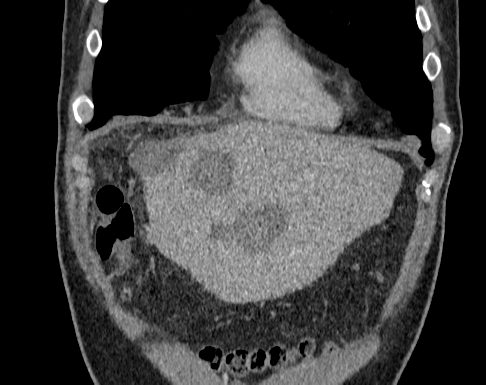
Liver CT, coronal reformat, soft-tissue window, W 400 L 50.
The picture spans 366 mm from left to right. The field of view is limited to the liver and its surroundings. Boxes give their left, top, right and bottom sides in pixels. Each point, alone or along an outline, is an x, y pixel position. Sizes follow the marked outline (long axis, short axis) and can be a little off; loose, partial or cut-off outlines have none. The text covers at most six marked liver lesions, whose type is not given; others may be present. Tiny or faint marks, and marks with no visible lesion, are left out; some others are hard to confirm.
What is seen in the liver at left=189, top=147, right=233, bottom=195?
Hypoattenuating lesion mostly in the left hepatic lobe, about 4.0 x 3.6 cm. It is hypoattenuating to the liver parenchyma by about 35 HU (40 versus 75 HU).
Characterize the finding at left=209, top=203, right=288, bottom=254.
Hypoattenuating mass lesion in the left lobe, about 6.1 x 3.9 cm. It measures about 45 HU against about 85 HU in the liver around it.
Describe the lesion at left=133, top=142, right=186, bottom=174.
Hypoattenuating lesion in the liver, subcapsular, about 4.3 x 2.4 cm. It measures about 30 HU against about 75 HU in the liver around it.